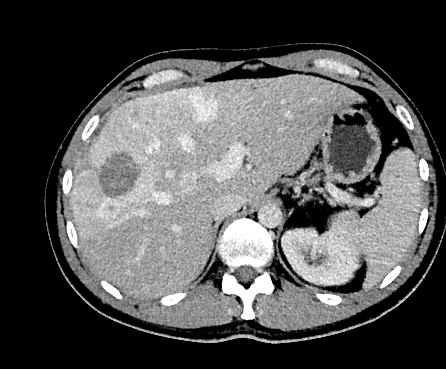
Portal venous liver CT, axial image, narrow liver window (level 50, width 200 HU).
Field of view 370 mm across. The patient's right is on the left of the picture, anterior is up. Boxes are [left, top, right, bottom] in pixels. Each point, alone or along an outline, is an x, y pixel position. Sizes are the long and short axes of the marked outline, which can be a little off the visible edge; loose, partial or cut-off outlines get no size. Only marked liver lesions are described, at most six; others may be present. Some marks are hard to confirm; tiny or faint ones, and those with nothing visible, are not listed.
{"findings": "This slice shows a rounded poorly enhancing, hypoattenuating mass lesion in the right liver lobe. It is larger on the slices above.", "appearance": "It is hypoattenuating to the liver parenchyma by about 50 HU (50 versus 100 HU).", "position": "(117, 176).", "impression": "Rounded poorly enhancing, hypoattenuating mass lesion in the right liver lobe on this slice."}